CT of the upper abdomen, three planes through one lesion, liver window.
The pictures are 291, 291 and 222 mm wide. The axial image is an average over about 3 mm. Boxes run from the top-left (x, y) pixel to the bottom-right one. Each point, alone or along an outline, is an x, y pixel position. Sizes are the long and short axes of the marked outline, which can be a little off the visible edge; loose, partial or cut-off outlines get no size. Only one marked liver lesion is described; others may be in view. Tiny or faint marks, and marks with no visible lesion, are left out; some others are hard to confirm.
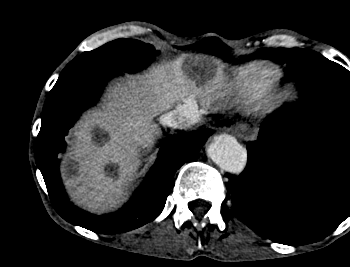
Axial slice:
A hypoattenuating mass lesion is seen in the left lobe; it measures about 31 by 28 mm on this slice. It is hypoattenuating to the liver parenchyma by about 35 HU (60 versus 95 HU). Position: (181, 54) to (217, 87).
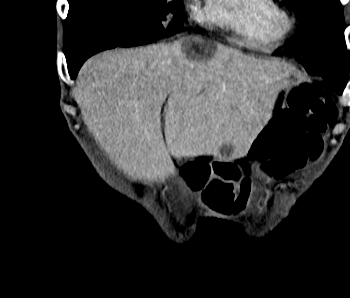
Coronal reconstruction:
31 by 24 mm. Position: (181, 35) to (217, 62).
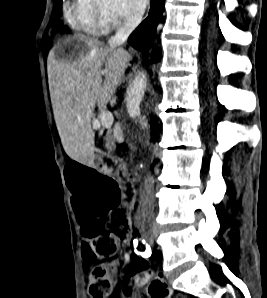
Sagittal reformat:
30 by 23 mm. It lies within (54, 35) to (88, 62).
Conclusion: The lesion has a longest axial diameter of 32 mm over all slices, spans 23 mm from top to bottom and holds about 11 mL.